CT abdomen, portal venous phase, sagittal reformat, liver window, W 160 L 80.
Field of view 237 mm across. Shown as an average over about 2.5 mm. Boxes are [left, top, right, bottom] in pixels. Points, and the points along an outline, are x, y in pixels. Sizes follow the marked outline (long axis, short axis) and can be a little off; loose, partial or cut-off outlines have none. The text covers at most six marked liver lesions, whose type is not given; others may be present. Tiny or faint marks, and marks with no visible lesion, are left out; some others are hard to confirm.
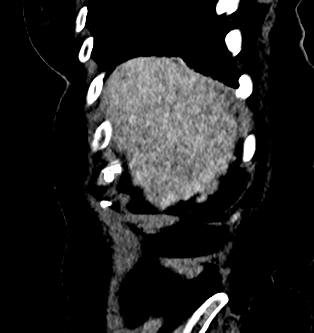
On this image: This plane shows a mildly hypoattenuating lesion in the right liver lobe. It measures about 75 HU against about 85 HU in the liver around it. Position: (177, 158).
Impression: Mildly hypoattenuating lesion in the right liver lobe on this plane.